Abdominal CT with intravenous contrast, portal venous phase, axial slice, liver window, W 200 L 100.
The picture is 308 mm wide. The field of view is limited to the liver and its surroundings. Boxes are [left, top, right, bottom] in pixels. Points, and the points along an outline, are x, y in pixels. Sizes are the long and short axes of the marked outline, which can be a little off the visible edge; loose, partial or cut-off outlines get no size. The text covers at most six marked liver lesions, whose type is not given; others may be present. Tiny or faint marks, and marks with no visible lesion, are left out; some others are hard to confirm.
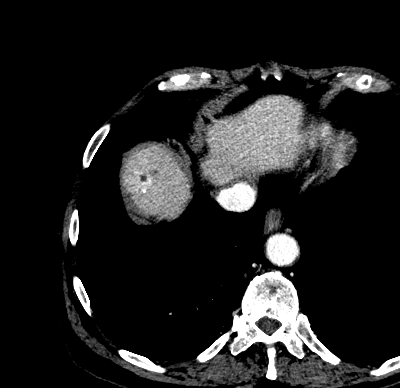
This slice shows two marked liver lesions. (1) Hypoattenuating lesion in the right liver lobe, at (154, 172). It is larger on the slices above. (2) Hypoattenuating lesion, 0.4 cm, in the right lobe, within [141, 176, 145, 180]. At this size, lesion 2 is too small to characterize.